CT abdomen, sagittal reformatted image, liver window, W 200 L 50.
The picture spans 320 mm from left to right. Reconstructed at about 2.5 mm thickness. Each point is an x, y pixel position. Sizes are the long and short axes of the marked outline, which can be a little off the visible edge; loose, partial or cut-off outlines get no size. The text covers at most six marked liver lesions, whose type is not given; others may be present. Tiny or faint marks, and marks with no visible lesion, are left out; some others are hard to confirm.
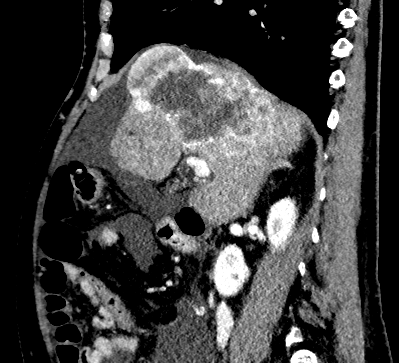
Two marked liver lesions are seen on this plane. (1) Large lobulated heterogeneous lesion, in the liver, at (200, 107). (2) 0.8 cm hypoattenuating focal lesion in the liver, at (262, 110). Lesion 1 is heterogeneous, ranging from about 15 to 105 HU. It could be a cluster of lesions or two adjacent lesions that have merged.